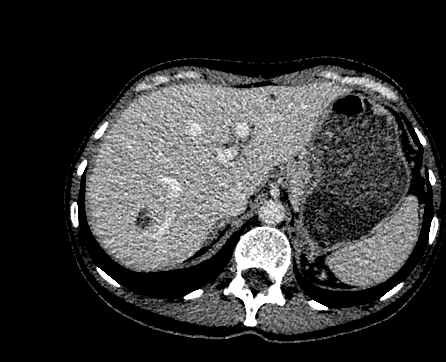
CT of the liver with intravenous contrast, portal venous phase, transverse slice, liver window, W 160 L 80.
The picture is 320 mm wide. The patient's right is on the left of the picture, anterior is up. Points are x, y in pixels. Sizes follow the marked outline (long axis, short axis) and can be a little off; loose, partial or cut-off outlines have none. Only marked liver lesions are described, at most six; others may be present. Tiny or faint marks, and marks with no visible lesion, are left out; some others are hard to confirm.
- Findings: Two focal liver lesions are marked on this slice. (1) Hypoattenuating lesion in the right liver lobe, at (143, 220). It is larger on the slices below. (2) Hypoattenuating lesion, 5 mm, in the left liver lobe, at (272, 96). Lesion 2 is too small to characterize.
- Appearance: Lesion 1 is hypoattenuating to the liver parenchyma by about 60 HU (40 versus 100 HU). It is well circumscribed.
- Impression: Multiple liver lesions in both lobes.